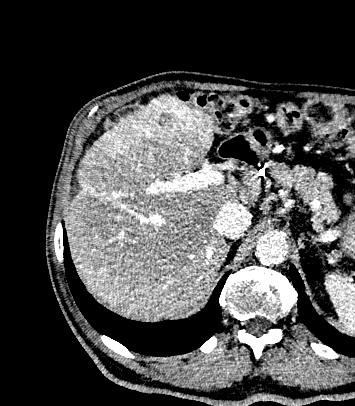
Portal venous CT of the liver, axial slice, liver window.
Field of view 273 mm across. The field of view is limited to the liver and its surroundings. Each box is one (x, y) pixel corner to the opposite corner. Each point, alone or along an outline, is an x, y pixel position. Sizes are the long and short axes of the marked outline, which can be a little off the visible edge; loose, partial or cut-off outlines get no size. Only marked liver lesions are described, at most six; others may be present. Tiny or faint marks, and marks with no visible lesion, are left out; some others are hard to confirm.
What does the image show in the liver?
This slice shows a rounded hypoattenuating focal lesion in the liver, about 12 x 12 mm.
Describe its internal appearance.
Its attenuation is about 70 HU; the adjacent liver is about 100 HU.
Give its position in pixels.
Outline: 162,113 169,113 172,115 172,121 169,126 162,126 159,124 158,121.